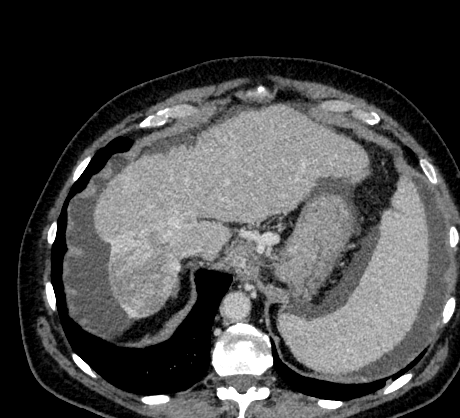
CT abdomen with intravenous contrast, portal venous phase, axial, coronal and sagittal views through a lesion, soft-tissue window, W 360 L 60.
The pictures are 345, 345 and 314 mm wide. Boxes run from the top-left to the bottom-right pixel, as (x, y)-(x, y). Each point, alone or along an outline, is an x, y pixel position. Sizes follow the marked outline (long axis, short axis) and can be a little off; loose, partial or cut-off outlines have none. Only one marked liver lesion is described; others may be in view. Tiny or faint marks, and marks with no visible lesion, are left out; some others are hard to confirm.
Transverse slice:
Hypoattenuating mass lesion mainly in the right lobe, subcapsular, about 6.5 x 4.6 cm. It is hypoattenuating to the liver parenchyma by about 30 HU (90 versus 120 HU). It shows heterogeneous contrast enhancement, from about 60 to 130 HU. It lies within (109, 233)-(171, 317).
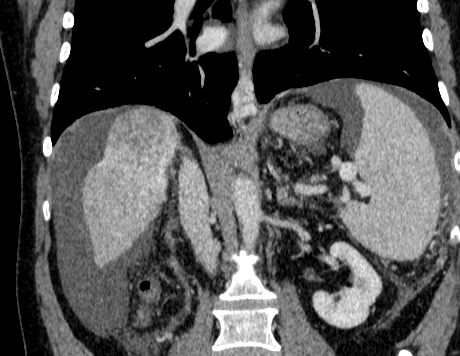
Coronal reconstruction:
5.4 x 4.2 cm. Its bounding box is (108, 108)-(170, 164).
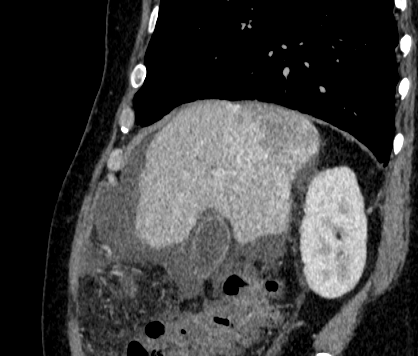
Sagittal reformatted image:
It lies at (285, 137).
Impression: Hypoattenuating mass lesion mainly in the right lobe.